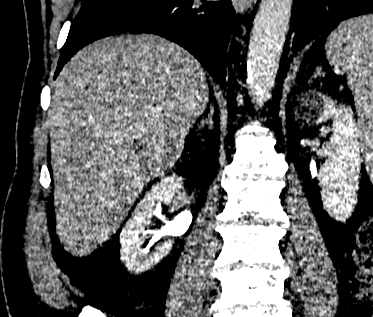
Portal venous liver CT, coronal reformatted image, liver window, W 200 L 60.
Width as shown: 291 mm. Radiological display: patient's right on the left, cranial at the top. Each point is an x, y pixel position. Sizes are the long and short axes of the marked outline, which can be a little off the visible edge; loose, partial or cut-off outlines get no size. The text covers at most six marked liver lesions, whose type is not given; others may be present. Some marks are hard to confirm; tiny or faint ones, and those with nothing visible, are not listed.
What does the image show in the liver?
There is a faintly hypoattenuating lesion in the right liver lobe.
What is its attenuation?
It measures about 60 HU against about 75 HU in the liver around it. It enhances only in part, measuring from about 20 to 105 HU.
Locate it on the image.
Location on the image: (156, 153).